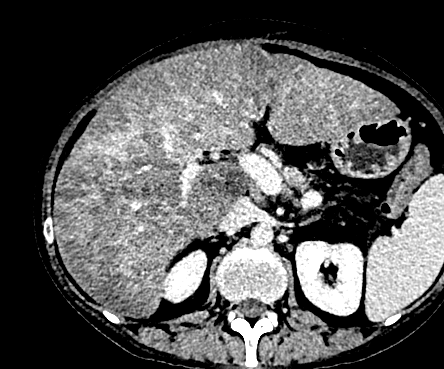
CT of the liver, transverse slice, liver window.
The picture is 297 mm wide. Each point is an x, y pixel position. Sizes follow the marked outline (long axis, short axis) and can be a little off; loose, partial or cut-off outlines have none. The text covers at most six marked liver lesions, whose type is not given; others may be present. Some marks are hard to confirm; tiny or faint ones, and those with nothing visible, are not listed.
Description: This slice shows at least three marked areas, which belong to at least two liver lesions. (1a) Large heterogeneous part, mainly in the right lobe, at (148, 176). (1b) Lobulated hypoattenuating part, in the right hepatic lobe, posteriorly, abutting the liver capsule, at (107, 288). (2) Hypoattenuating focal lesion in the right hepatic lobe, toward the front, at (102, 125). It is larger on the slices above. Part 1a's attenuation is heterogeneous, from about 15 to 75 HU. Its outline is notched, as when neighboring lesions touch.
Conclusion: Multiple liver lesions in the right lobe.